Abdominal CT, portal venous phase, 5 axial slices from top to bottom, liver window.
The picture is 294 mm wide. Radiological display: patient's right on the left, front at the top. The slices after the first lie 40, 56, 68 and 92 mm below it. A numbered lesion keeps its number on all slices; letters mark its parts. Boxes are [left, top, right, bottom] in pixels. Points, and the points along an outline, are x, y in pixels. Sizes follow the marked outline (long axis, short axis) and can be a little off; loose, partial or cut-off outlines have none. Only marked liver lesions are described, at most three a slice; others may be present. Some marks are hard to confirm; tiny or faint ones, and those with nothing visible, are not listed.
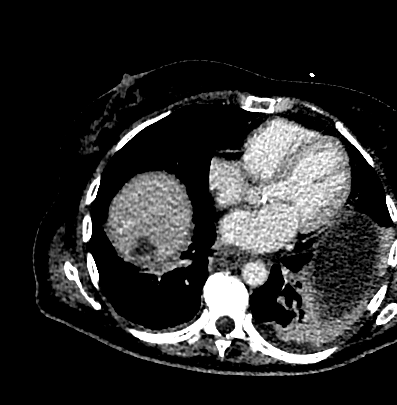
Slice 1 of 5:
(1) There is a round hypoattenuating lesion in the right hepatic lobe, measuring about 2.0 x 1.7 cm. It is hypoattenuating to the liver parenchyma by about 55 HU (30 versus 85 HU). Location on the image: [130, 237, 156, 259].
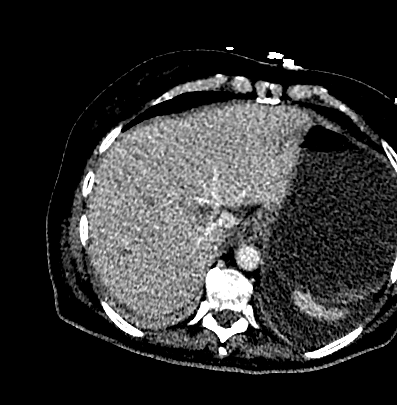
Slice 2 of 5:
(2) A round hypoattenuating lesion is seen in the liver. It is larger on the slices below. It is hypoattenuating to the liver parenchyma by about 35 HU (65 versus 100 HU). Location on the image: (202, 213).
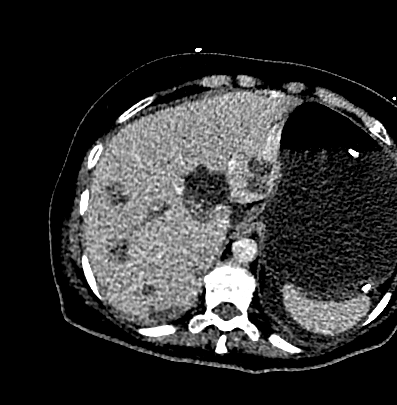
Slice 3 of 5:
This slice shows six marked liver lesions. (2) Hypoattenuating lesion, 4.2 x 3.4 cm, in the liver, within [183, 166, 228, 222]. (3) 2.9 x 2.1 cm oval hypoattenuating lesion mostly in the left hepatic lobe, within [245, 157, 272, 194]. (4) Hypoattenuating, poorly enhancing lesion, 1.9 x 1.6 cm, in the right liver lobe, within [106, 182, 129, 205]. Lesion 2's attenuation is about 25 HU; the adjacent liver is about 95 HU. It enhances only in part, measuring from about 0 to 75 HU.
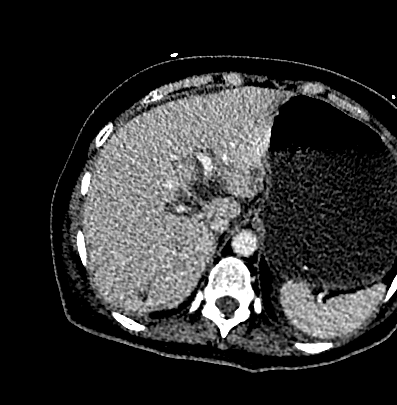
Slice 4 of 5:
This slice shows at least two marked liver lesions. (3) Hypoattenuating lesion in the liver, at (256, 174). It is larger on the slices above. (5) Poorly enhancing, hypoattenuating lesion in the right lobe, toward the back, at (144, 294). Lesion 3 is hypoattenuating to the liver parenchyma by about 40 HU (60 versus 100 HU).
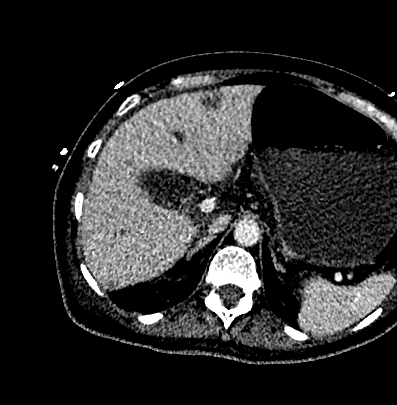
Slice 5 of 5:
(6) There is a poorly enhancing, hypoattenuating lesion in the left hepatic lobe, measuring about 1.6 x 1.3 cm. Its attenuation is about 50 HU; the adjacent liver is about 100 HU. It lies within [201, 92, 221, 109].
Summary: These slices show eight marked liver lesions in both lobes. The largest spans 34 mm transverse, 47 mm anteroposterior and 34 mm craniocaudal, volume about 21 mL.